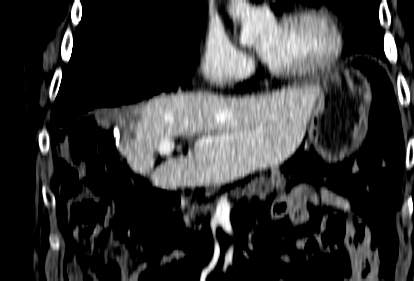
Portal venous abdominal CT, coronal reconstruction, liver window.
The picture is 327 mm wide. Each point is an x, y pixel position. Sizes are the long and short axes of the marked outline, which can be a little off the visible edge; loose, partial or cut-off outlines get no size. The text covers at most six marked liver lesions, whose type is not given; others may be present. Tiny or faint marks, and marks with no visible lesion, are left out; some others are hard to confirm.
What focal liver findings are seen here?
Hypoattenuating, poorly enhancing lesion in the liver.
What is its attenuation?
It is hypoattenuating to the liver parenchyma by about 55 HU (55 versus 110 HU).
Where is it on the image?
Location on the image: (117, 118).